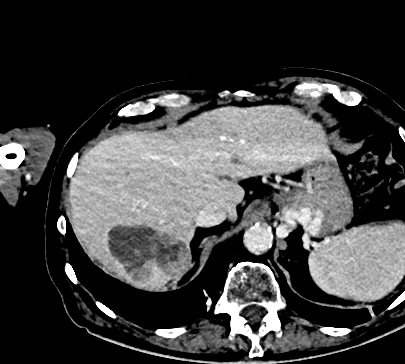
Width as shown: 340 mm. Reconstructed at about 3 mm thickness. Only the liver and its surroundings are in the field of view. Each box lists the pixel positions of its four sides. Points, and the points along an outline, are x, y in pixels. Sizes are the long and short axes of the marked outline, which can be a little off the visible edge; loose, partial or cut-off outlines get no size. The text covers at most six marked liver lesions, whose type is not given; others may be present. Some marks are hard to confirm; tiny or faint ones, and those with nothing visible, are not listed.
Portal venous abdominal CT, axial slice, liver window.
Description: There is an ovoid poorly enhancing, hypoattenuating lesion in the right liver lobe, measuring about 71 x 44 mm. It is hypoattenuating to the liver parenchyma by about 50 HU (45 versus 95 HU). Its outline runs through (115, 226) (129, 227) (147, 226) (161, 233) (171, 234) (185, 244) (188, 251) (188, 260) (180, 270) (174, 272) (169, 273) (157, 269) (147, 276) (134, 277) (126, 270) (124, 265) (111, 253) (108, 242) (109, 232).
Impression: Ovoid poorly enhancing, hypoattenuating lesion in the right liver lobe, up to 7.1 cm here.